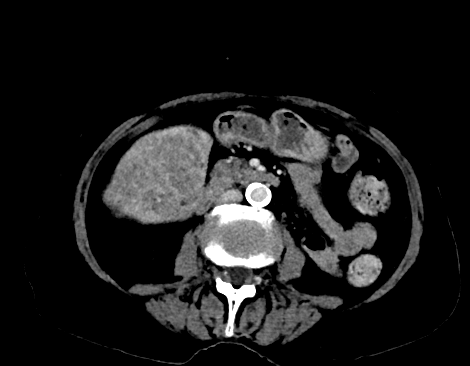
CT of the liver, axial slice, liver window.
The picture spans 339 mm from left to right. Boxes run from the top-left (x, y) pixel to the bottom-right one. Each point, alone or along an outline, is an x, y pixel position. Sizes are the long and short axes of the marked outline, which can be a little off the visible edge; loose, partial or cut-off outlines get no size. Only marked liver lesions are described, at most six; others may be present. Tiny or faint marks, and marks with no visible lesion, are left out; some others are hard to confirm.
On this image: A large lesion is seen mainly in the right lobe. Position: (163, 176).
Impression: Large lesion mainly in the right lobe.